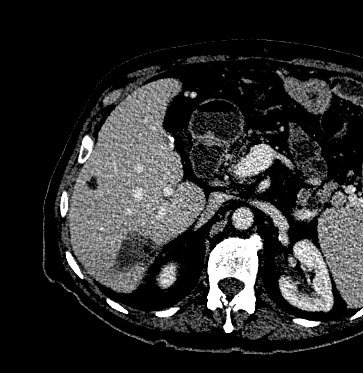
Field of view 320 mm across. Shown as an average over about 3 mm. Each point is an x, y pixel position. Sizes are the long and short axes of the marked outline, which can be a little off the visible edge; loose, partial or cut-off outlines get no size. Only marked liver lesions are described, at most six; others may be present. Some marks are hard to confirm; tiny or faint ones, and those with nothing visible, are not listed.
Portal venous CT of the liver, axial image, liver window, W 180 L 90.
On this image: This slice shows two marked liver lesions. (1) 3.8 x 3.2 cm round poorly enhancing, hypoattenuating mass lesion in the right liver lobe, posteriorly, at (135, 249). (2) Hypoattenuating lesion, 1.1 x 1.0 cm, in the right hepatic lobe, at (92, 183). Lesion 1's attenuation is about 35 HU; the adjacent liver is about 90 HU.
Summary: Multiple liver lesions in the right lobe, up to 3.8 cm here.